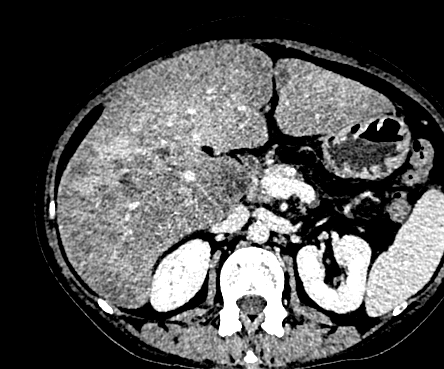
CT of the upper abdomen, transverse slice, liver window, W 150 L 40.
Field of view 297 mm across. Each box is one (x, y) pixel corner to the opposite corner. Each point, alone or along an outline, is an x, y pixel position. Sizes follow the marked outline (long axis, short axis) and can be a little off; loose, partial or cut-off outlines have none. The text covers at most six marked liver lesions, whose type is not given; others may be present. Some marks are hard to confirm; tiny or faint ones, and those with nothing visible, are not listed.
On this image: This slice shows at least three marked areas, which belong to at least two liver lesions. (1a) Large heterogeneous part mostly in the right hepatic lobe, at (153, 181). (1b) Hypoattenuating part, in the right liver lobe, posteriorly, at (111, 286). (2) 10 by 7 mm ovoid hypoattenuating lesion in the left hepatic lobe, within (278, 68) to (288, 82). Part 1a's outline is notched, as when neighboring lesions touch.
Conclusion: Multiple liver lesions in both lobes.